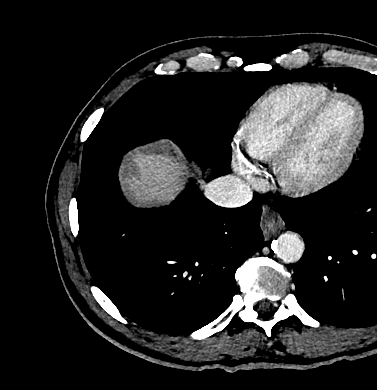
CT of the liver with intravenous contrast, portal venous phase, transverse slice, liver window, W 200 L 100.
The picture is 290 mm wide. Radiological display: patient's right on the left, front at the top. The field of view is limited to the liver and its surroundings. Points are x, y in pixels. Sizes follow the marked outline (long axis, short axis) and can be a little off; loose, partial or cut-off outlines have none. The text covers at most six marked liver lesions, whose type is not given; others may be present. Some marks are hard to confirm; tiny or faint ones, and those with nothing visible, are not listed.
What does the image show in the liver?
This slice shows a hypoattenuating lesion in the right lobe. This slice passes near its upper end.
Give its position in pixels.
Position: (133, 170).